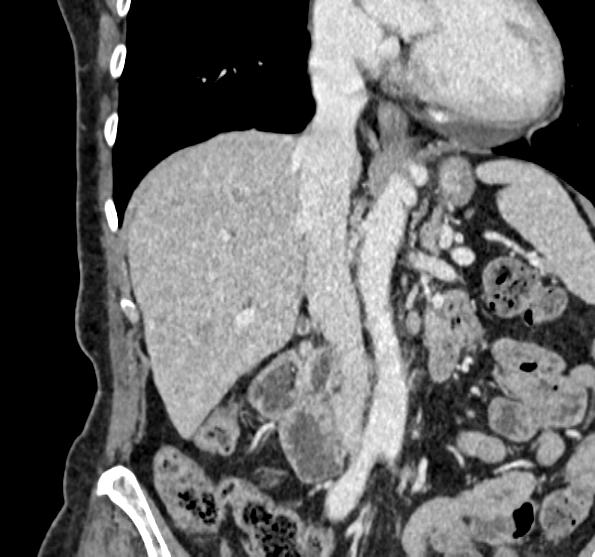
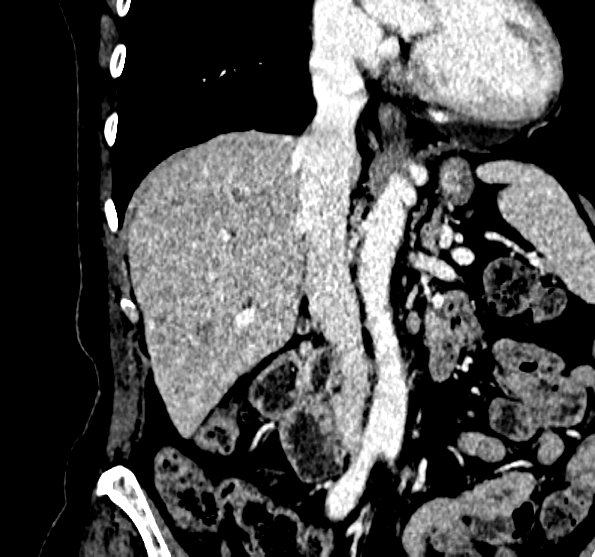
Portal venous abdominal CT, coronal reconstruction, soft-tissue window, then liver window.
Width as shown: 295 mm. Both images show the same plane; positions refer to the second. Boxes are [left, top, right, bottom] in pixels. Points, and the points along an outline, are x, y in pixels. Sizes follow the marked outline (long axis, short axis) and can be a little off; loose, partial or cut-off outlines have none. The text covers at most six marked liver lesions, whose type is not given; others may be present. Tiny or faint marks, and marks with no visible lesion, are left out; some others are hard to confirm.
Description: Two marked liver lesions are seen on this plane. (1) Rounded hypoattenuating focal lesion, 10 x 9 mm, in the right liver lobe, within [196, 321, 215, 338]. (2) Hypoattenuating focal lesion, 6 mm, in the right liver lobe, within [155, 315, 165, 324]. Lesion 2 is too small to characterize. Lesion 1 is hypoattenuating to the liver parenchyma by about 40 HU (85 versus 125 HU).
IMPRESSION: Two liver lesions in the right lobe, the largest 1.0 cm on this plane.